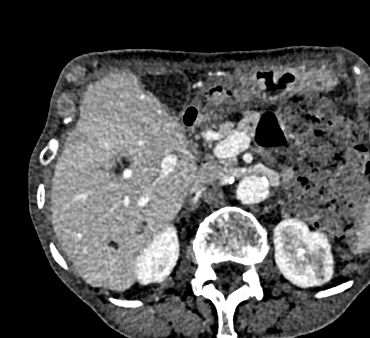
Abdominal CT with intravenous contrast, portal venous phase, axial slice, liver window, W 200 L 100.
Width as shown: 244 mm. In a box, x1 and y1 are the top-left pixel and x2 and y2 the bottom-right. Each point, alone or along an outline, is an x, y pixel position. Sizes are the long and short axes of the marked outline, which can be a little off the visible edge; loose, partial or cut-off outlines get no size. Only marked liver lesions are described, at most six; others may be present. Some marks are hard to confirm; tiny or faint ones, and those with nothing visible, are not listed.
At least two marked liver lesions are seen on this slice. (1) 14 x 9 mm hypoattenuating, poorly enhancing lesion in the right hepatic lobe, outline 122,157 128,159 130,164 119,175 117,175 112,171 112,168 116,159. (2) 6 x 4 mm hypoattenuating lesion in the right lobe, toward the back, outline 110,241 116,242 117,247 112,247 109,244. At this size, lesion 2 is too small to characterize. Lesion 1 measures about 45 HU against about 125 HU in the liver around it. Its margin is well defined.